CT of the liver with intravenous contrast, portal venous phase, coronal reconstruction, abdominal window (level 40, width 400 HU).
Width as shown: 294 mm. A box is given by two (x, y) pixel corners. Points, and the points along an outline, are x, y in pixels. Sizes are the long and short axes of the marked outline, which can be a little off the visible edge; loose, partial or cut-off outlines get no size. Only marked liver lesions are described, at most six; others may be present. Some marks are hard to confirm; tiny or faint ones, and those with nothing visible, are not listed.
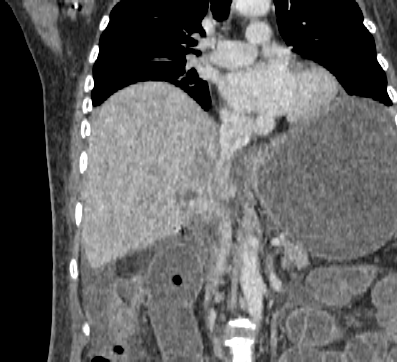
FINDINGS: Oval hypoattenuating lesion in the liver, about 2.4 x 1.7 cm. It measures about 60 HU against about 90 HU in the liver around it. Its edge follows (198, 149) (206, 149) (207, 151) (210, 151) (211, 156) (214, 159) (214, 169) (212, 170) (210, 175) (208, 177) (204, 177) (203, 180) (197, 180) (196, 177) (192, 177) (191, 175) (191, 165) (193, 157) (195, 151) (197, 151).
Conclusion: Oval hypoattenuating lesion in the liver, 2.4 cm on this plane.